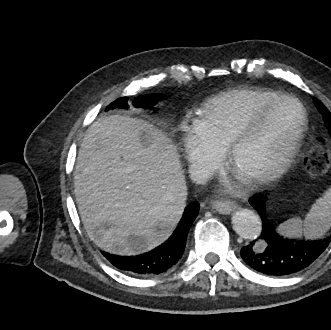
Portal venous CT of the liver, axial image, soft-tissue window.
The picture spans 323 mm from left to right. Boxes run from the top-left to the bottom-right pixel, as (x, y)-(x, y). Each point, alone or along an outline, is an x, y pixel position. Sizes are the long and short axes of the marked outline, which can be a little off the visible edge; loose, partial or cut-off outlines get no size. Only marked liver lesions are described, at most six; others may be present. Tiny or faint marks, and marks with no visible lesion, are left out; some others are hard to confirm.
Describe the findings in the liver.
This slice shows at least four marked areas, which belong to at least two liver lesions. (1a) 4.1 x 2.0 cm poorly enhancing, hypoattenuating part in the right lobe, posteriorly, within (110, 234)-(150, 253). (1b) 2.4 x 1.4 cm oval poorly enhancing, hypoattenuating part in the right liver lobe, posteriorly, within (91, 221)-(112, 240). (1c) 1.8 x 1.4 cm poorly enhancing, hypoattenuating part in the right liver lobe, toward the back, within (153, 223)-(170, 238). (2) Hypoattenuating, poorly enhancing lesion in the liver, at (145, 138). This slice passes near its lower end.
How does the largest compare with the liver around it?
Part 1a measures about 40 HU against about 75 HU in the liver around it.